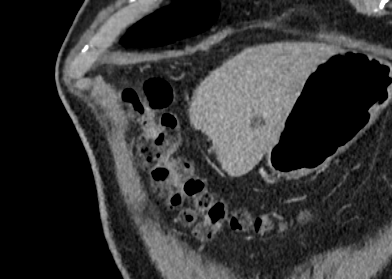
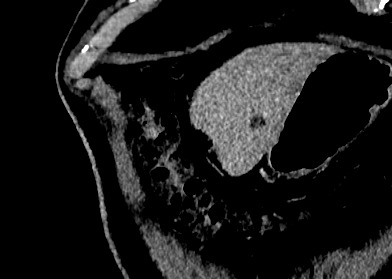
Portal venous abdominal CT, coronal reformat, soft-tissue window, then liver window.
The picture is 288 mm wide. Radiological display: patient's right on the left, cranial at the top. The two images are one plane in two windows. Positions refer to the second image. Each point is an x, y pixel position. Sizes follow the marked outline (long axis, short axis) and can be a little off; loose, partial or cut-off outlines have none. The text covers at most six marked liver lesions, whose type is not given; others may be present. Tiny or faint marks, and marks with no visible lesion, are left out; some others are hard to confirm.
Description: There is a hypoattenuating lesion in the left liver lobe, measuring about 12 by 12 mm. Its attenuation is about 25 HU; the adjacent liver is about 85 HU. It is well circumscribed. It lies at (257, 121).
Conclusion: Hypoattenuating lesion in the left liver lobe, up to 1.2 cm here.